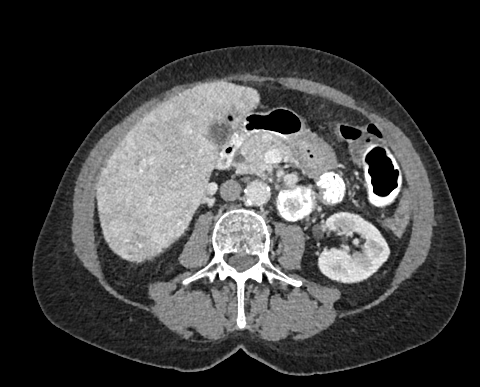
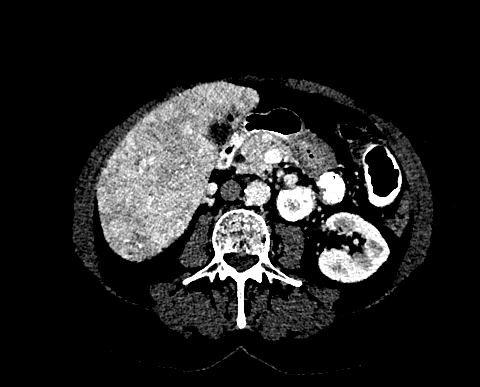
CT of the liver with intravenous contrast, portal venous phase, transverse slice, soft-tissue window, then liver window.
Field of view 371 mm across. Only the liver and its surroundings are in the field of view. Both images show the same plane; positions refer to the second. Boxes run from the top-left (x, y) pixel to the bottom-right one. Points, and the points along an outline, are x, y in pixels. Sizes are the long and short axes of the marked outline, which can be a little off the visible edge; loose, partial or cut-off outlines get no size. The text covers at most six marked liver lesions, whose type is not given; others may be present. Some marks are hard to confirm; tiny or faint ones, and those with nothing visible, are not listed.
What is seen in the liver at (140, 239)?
Hypoattenuating lesion in the right lobe. It is larger on the slices above.
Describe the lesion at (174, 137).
Faintly hypoattenuating mass in the liver. Its attenuation is about 115 HU; the adjacent liver is about 125 HU.